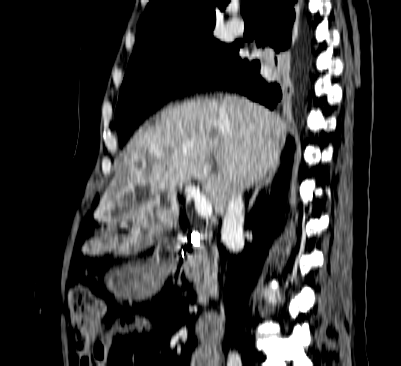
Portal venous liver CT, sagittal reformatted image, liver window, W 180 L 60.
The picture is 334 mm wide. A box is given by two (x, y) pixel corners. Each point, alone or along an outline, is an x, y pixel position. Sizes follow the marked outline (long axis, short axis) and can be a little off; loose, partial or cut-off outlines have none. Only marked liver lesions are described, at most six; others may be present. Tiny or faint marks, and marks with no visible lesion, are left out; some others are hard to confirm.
{"findings": "There are at least three marked areas on this plane; they are parts of at least two liver lesions. (1a) Large slightly hypoattenuating part in the left liver lobe, at (131, 205). (2) 1.3 x 0.8 cm hypoattenuating lesion in the liver, within (209, 162)-(218, 176). (1b) 0.8 x 0.6 cm hypoattenuating part in the left lobe, within (135, 159)-(142, 167).", "appearance": "Part 1a measures about 60 HU against about 75 HU in the liver around it. It enhances only in part, measuring from about 25 to 85 HU. It may consist of adjoining lesions.", "impression": "Multiple liver lesions. All are hypoattenuating to the liver."}